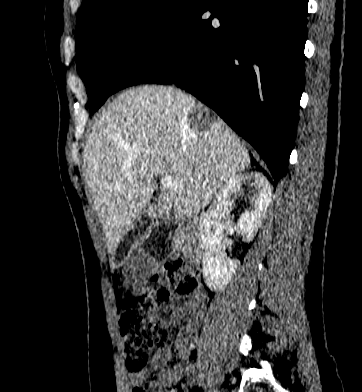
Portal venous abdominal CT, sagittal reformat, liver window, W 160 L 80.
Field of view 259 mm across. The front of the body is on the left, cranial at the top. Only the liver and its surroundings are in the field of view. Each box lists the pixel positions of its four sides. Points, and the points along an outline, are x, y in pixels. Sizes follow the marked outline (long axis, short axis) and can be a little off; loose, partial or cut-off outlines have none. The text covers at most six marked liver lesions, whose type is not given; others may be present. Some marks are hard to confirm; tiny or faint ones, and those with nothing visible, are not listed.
Description: Rounded hypoattenuating lesion in the liver, abutting the liver capsule, about 21 x 19 mm. It measures about 65 HU against about 105 HU in the liver around it. Location on the image: left=188, top=105, right=215, bottom=133.
Summary: Rounded hypoattenuating lesion, 2.1 cm, in the liver.